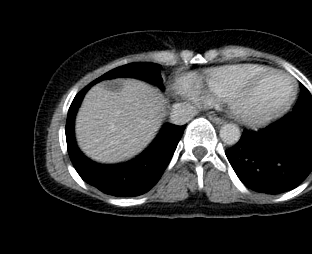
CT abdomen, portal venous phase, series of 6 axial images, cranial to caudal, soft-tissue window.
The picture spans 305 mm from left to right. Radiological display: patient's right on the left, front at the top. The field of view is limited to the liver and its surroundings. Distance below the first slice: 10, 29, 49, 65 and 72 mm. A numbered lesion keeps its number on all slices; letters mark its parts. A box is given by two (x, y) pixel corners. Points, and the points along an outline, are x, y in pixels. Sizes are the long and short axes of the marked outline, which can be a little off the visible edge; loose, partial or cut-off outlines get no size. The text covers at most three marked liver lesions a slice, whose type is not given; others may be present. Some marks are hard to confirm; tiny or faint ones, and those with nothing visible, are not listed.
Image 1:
(1) An ovoid hypoattenuating, poorly enhancing focal lesion is seen in the right liver lobe, anteriorly; it measures about 2.0 x 1.3 cm on this slice. It is hypoattenuating to the liver parenchyma by about 60 HU (35 versus 95 HU). It lies within (104, 79)-(123, 91).
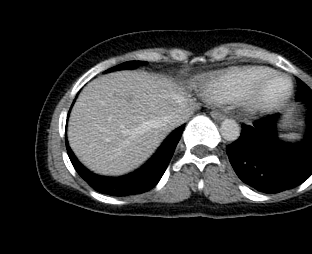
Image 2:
(2) A hypoattenuating lesion is seen in the right lobe, toward the front; it measures about 0.8 x 0.6 cm on this slice. At this size it is too small to characterize. It lies within (126, 95)-(132, 101).
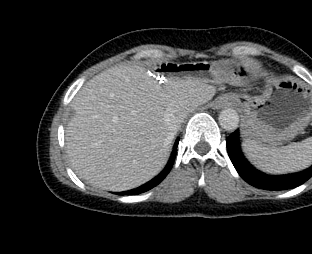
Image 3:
(3) This slice shows a hypoattenuating, poorly enhancing lesion in the right liver lobe, about 1.0 x 0.8 cm. Its attenuation is about 50 HU; the adjacent liver is about 105 HU. Location on the image: (66, 109)-(74, 116).
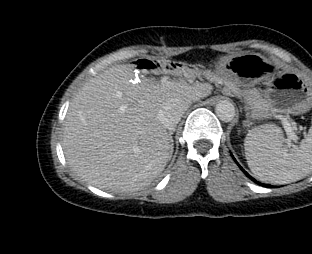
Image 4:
No liver lesion is outlined on this slice.
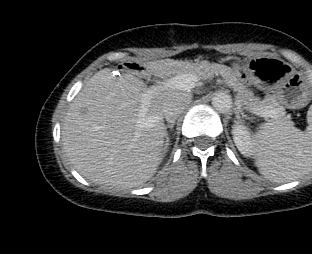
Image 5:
(4) Hypoattenuating focal lesion in the right hepatic lobe, about 1.0 x 0.9 cm. It measures about 70 HU against about 105 HU in the liver around it. Its bounding box is (79, 107)-(88, 115).
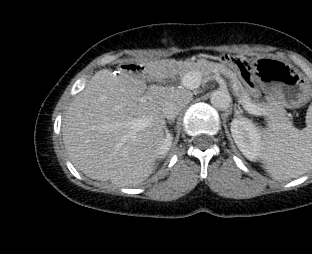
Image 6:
(5) This slice shows a hypoattenuating lesion in the right lobe, toward the back, about 0.4 cm. It is too small to characterize. It lies within (107, 180)-(111, 183).
Summary: These slices show five marked liver lesions in the right lobe. The largest spans 20 mm transverse, 14 mm anteroposterior and 16 mm craniocaudal, volume about 1.9 mL.